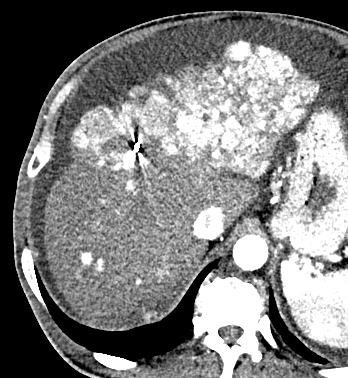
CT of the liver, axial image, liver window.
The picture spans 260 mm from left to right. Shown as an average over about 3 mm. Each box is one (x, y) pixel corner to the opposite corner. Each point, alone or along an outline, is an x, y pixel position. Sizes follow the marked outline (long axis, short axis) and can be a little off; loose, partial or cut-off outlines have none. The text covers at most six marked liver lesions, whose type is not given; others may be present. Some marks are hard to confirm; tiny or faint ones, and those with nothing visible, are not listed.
Description: Five focal liver lesions are marked on this slice. (1) Lobulated hyperattenuating lesion, 195 x 100 mm overall, in the liver, outline 236,39 284,54 319,85 317,97 262,175 246,177 219,167 172,161 145,167 143,184 134,191 125,191 98,170 83,176 72,168 70,135 84,113 111,109 130,88 156,71 207,62. (2) Hyperattenuating focal lesion, 12 x 10 mm, in the right liver lobe, toward the back, outline 161,266 167,266 170,269 171,276 169,279 163,280 159,276 159,268. (3) 11 x 9 mm rounded hyperattenuating lesion in the right hepatic lobe, posteriorly, outline 82,252 88,252 91,255 91,261 87,265 83,265 80,262 80,254. (4) Hyperattenuating lesion, in the right liver lobe, posteriorly, at (100, 264). (5) 10 x 9 mm rounded hyperattenuating lesion in the right liver lobe, toward the back, subcapsular, outline 144,310 150,310 153,313 153,317 151,320 145,321 142,318 142,312. Lesion 1's attenuation is about 80 HU; the adjacent liver is about 30 HU. Its attenuation is heterogeneous. It may consist of adjoining lesions. A markedly hyperattenuating focus of over 1000 HU lies within it at (136, 148).
Summary: Multiple liver lesions in both lobes, up to 19.5 cm here. All are hyperattenuating to the liver.